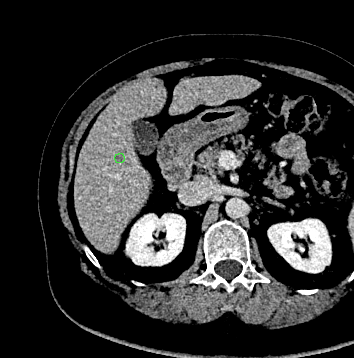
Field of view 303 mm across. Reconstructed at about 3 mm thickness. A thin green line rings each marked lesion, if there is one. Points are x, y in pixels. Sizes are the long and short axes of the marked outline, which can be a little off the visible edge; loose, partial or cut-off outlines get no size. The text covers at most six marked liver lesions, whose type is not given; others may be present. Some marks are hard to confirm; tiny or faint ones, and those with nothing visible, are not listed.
CT abdomen with intravenous contrast, portal venous phase, transverse slice, liver window, W 200 L 60.
FINDINGS: A hypoattenuating lesion is seen in the right hepatic lobe; it measures about 8 mm on this slice.
Summary: Hypoattenuating lesion, 8 mm, in the right hepatic lobe.